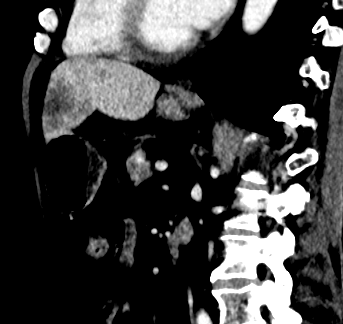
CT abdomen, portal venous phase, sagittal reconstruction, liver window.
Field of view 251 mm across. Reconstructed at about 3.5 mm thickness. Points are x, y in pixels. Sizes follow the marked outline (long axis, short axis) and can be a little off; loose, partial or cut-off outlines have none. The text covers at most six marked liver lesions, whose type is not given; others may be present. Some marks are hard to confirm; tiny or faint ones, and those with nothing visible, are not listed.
Description: A hypoattenuating lesion is seen in the left liver lobe, subcapsular; it measures about 39 by 34 mm on this plane. Its attenuation is about 65 HU; the adjacent liver is about 100 HU. It shows heterogeneous contrast enhancement, from about 40 to 90 HU.
Summary: Hypoattenuating lesion in the left liver lobe, up to 3.9 cm here.